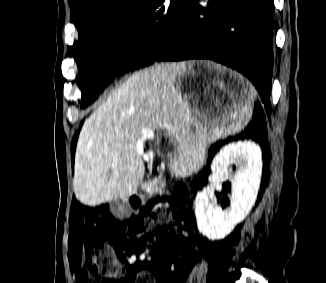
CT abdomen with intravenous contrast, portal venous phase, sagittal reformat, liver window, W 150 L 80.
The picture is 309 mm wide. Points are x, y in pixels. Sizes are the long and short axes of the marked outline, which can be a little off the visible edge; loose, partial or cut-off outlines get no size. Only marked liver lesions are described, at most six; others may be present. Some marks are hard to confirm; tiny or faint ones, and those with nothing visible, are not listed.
- Findings: This plane shows two marked liver lesions. (1) 7.2 x 6.0 cm poorly enhancing, hypoattenuating lesion in the right lobe, subcapsular, at (214, 94). (2) Hypoattenuating, poorly enhancing lesion, in the right hepatic lobe, at (166, 145). This plane passes near its edge.
- Appearance: Lesion 1's attenuation is about 50 HU; the adjacent liver is about 100 HU.
- Impression: Two liver lesions in the right lobe, the largest 7.2 cm on this plane.